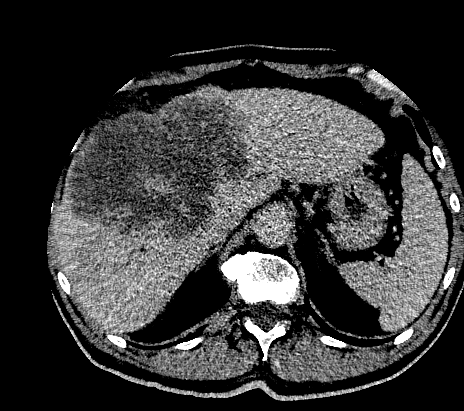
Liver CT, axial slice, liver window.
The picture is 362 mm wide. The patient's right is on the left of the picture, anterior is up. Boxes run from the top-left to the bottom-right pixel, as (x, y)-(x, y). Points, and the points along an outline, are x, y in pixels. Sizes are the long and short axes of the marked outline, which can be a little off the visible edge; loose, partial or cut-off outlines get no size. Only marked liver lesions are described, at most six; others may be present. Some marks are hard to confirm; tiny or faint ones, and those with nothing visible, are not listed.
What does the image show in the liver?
A hypoattenuating mass lesion is seen in the liver; it measures about 15.1 x 11.0 cm on this slice.
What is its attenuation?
It measures about 35 HU against about 75 HU in the liver around it.
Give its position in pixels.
Its bounding box is (69, 92)-(247, 240).